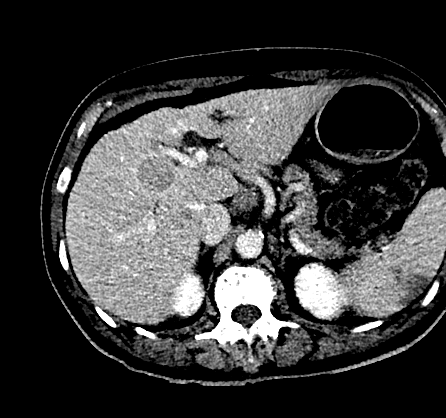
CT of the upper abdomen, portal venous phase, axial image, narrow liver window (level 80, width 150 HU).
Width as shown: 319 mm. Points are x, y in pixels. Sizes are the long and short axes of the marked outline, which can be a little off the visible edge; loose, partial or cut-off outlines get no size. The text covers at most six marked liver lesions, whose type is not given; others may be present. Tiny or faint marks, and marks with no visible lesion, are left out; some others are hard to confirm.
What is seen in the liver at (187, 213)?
Hypoattenuating focal lesion in the liver. This slice passes near its lower end.
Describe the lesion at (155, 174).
Slightly hypoattenuating focal lesion in the liver, about 26 x 23 mm. It measures about 90 HU against about 105 HU in the liver around it.